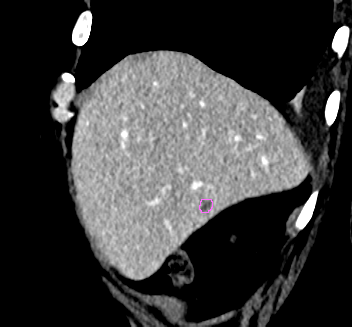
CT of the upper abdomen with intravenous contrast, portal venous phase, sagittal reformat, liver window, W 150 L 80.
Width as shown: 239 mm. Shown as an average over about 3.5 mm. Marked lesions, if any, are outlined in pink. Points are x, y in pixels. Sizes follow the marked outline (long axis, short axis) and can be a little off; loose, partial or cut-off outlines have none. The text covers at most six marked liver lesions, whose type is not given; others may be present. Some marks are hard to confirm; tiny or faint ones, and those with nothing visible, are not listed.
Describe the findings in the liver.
This plane shows a hypoattenuating lesion in the right lobe, about 9 mm.